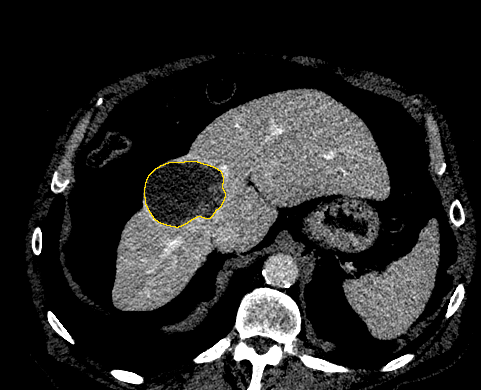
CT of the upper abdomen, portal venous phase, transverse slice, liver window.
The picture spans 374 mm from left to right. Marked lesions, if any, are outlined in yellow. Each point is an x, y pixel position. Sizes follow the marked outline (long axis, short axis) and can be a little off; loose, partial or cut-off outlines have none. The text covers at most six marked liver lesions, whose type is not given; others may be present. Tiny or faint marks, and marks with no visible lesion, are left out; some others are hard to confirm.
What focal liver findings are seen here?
There is an oval poorly enhancing, hypoattenuating mass lesion in the liver, abutting the liver capsule, measuring about 6.3 x 4.8 cm.
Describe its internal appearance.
It measures about 45 HU against about 130 HU in the liver around it. It is well defined.